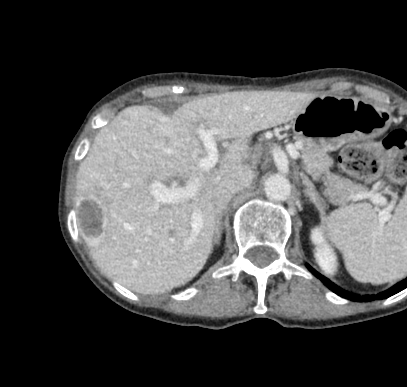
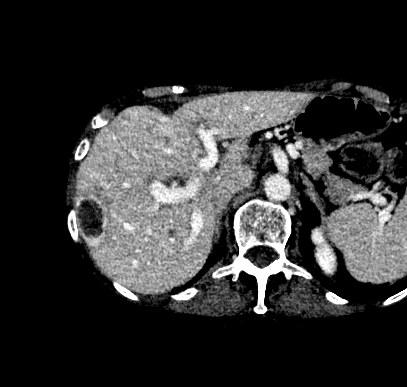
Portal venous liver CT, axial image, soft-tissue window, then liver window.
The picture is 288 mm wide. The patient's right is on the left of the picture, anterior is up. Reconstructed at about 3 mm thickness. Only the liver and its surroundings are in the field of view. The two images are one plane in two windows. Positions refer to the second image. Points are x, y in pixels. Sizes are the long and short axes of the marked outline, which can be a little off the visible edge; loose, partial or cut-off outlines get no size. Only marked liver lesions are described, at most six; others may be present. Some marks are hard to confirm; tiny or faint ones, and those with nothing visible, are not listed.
This slice shows two marked liver lesions. (1) 26 x 19 mm ovoid poorly enhancing, hypoattenuating lesion in the right liver lobe, at (89, 213). (2) Hypoattenuating lesion, 4 mm, in the right hepatic lobe, at (171, 232). At this size, lesion 2 is too small to characterize. Lesion 1 measures about 45 HU against about 120 HU in the liver around it. Its margin is well defined.